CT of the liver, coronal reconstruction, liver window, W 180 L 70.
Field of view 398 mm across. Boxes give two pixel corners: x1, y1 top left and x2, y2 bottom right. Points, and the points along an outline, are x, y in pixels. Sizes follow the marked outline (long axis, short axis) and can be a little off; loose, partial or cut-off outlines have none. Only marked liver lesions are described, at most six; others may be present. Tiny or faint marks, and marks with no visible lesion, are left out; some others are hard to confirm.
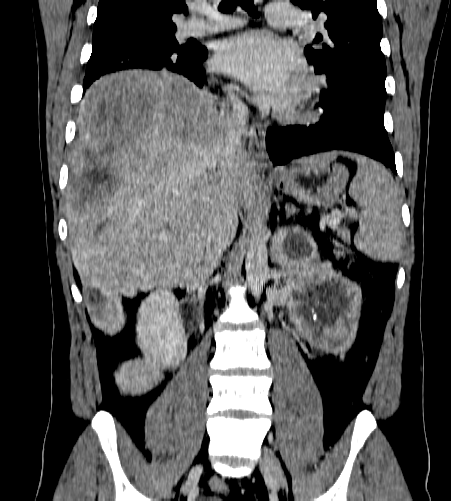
Two marked liver lesions are seen on this plane. (1) Large faintly hypoattenuating lesion, mostly in the right hepatic lobe, at (111, 127). (2) Lobulated hypoattenuating lesion in the right lobe, at (97, 303). Lesion 1 is hypoattenuating to the liver parenchyma by about 15 HU (65 versus 80 HU). It could be a cluster of lesions or two adjacent lesions that have merged.